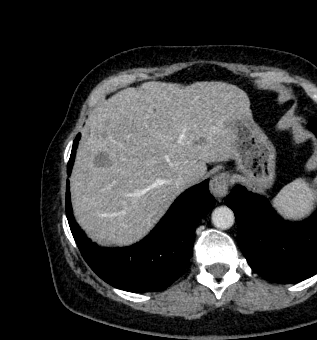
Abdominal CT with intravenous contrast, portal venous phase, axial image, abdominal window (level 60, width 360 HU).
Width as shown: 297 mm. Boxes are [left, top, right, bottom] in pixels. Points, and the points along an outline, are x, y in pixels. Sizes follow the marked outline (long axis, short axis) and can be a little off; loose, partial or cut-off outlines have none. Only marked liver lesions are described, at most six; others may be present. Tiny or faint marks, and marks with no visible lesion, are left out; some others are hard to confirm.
- Findings: This slice shows four marked liver lesions. (1) 17 x 16 mm round poorly enhancing, hypoattenuating lesion in the right lobe, within [94, 151, 110, 166]. (2) 13 x 8 mm ovoid hypoattenuating, poorly enhancing focal lesion in the left liver lobe, within [193, 137, 206, 145]. (3) Hypoattenuating lesion, in the left lobe, subcapsular, at (180, 87). (4) Hypoattenuating lesion in the liver, abutting the liver capsule, at (138, 88).
- Appearance: Lesion 1 is hypoattenuating to the liver parenchyma by about 50 HU (45 versus 95 HU).
- Impression: Four liver lesions in both lobes, the largest 1.7 cm on this slice. All are hypoattenuating to the liver.